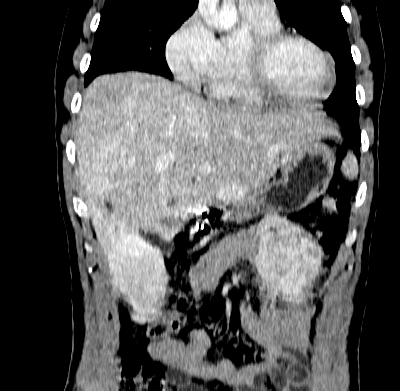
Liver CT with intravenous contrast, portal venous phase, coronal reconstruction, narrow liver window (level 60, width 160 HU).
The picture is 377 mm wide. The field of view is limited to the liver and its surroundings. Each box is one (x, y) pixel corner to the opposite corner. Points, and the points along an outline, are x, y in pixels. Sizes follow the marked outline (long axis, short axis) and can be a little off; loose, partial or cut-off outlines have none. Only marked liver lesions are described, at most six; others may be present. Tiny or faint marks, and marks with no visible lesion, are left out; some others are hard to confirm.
On this image: At least four marked liver lesions are seen on this plane. (1) Hyperattenuating lesion in the left hepatic lobe, at (235, 194). (2) Hypoattenuating lesion, 20 by 10 mm, in the liver, within (159, 217) to (179, 226). (3) 10 by 7 mm oval hypoattenuating focal lesion in the right hepatic lobe, within (105, 202) to (113, 211). (4) Hypoattenuating lesion, 8 by 6 mm, in the liver, within (168, 200) to (175, 205). Lesion 4 is too small to characterize. Lesion 1 measures about 105 HU against about 75 HU in the liver around it.
Impression: Multiple liver lesions in both lobes.